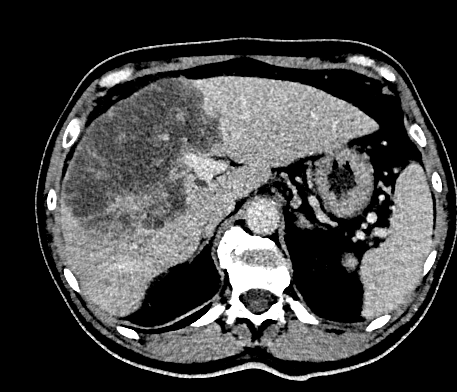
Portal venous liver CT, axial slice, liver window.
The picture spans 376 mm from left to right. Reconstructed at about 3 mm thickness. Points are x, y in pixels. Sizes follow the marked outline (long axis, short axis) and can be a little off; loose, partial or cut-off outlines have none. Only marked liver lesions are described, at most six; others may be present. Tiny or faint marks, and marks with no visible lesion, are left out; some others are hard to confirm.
- Findings: Hypoattenuating, poorly enhancing lesion mainly in the right lobe, subcapsular, about 148 by 104 mm.
- Appearance: It measures about 35 HU against about 80 HU in the liver around it.
- Impression: Hypoattenuating, poorly enhancing lesion mainly in the right lobe, 14.8 cm on this slice.